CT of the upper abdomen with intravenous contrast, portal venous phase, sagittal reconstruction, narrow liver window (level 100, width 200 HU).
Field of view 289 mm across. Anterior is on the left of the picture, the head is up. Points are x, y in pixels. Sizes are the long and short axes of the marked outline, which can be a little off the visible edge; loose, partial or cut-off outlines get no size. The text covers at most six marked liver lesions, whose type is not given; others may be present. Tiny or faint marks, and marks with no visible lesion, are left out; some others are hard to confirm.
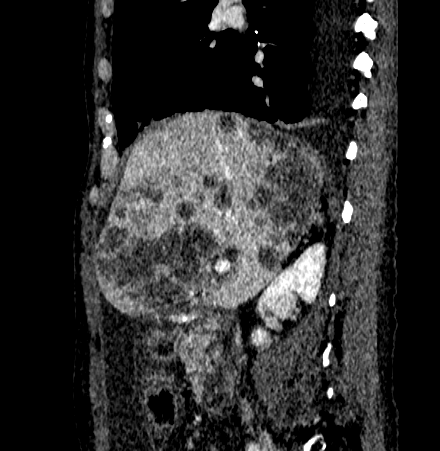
{"findings": "This plane shows four marked areas, which belong to three liver lesions. (1a) Large hypoattenuating part, in the liver, at (158, 273). (1b) Large lobulated hypoattenuating part in the liver, at (288, 200). (2) Rounded hypoattenuating lesion, 12 by 11 mm, in the liver, abutting the liver capsule, at (227, 122). (3) 6 mm hypoattenuating focal lesion in the liver, at (176, 181). At this size, lesion 3 is too small to characterize.", "appearance": "Part 1a measures about 60 HU against about 115 HU in the liver around it. It enhances only in part, measuring from about 30 to 110 HU. It may consist of adjoining lesions.", "impression": "Multiple liver lesions. All are hypoattenuating to the liver."}